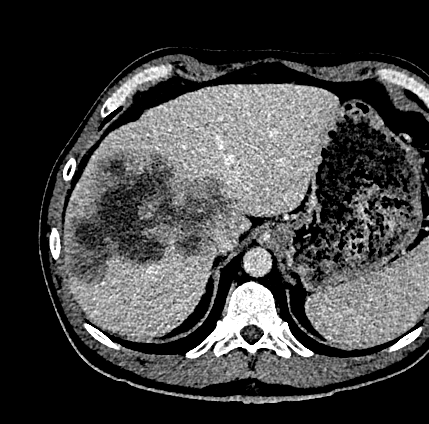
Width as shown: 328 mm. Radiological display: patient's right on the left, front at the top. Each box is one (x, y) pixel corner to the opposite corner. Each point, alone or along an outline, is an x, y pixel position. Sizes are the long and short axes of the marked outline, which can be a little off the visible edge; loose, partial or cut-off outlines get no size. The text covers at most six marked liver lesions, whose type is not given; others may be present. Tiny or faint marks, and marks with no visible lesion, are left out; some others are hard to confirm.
Portal venous CT of the liver, axial image, liver window.
Lobulated hypoattenuating lesion mostly in the right hepatic lobe, about 14.0 x 8.8 cm overall. Its attenuation is about 45 HU; the adjacent liver is about 90 HU. It enhances only in part, measuring from about 10 to 80 HU. It could be a cluster of lesions or two adjacent lesions that have merged. Location on the image: (68, 152) to (243, 282).